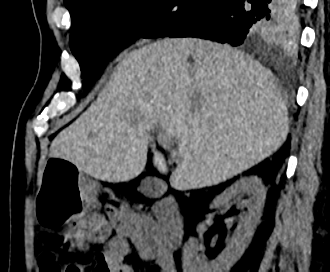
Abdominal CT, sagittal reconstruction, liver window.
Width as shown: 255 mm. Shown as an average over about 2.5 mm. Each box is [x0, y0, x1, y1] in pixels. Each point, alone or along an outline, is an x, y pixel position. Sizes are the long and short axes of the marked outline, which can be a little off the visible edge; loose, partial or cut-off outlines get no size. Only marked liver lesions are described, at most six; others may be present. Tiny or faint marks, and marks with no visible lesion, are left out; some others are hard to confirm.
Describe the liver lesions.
This plane shows a hypoattenuating focal lesion in the right liver lobe, about 6 mm. It is too small to characterize.
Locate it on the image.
It lies within [187, 56, 194, 62].